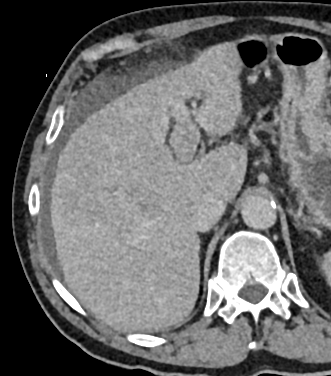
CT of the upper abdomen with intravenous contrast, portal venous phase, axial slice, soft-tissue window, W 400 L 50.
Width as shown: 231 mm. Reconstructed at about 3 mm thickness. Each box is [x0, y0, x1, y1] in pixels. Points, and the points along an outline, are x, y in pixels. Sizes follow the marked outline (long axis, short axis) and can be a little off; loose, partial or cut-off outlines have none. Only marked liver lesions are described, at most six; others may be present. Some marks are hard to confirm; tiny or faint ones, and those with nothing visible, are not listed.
A large lobulated lesion with heterogeneous enhancement is seen in the right hepatic lobe. It is larger on the slices above. It may consist of adjoining lesions. Position: (88, 202).